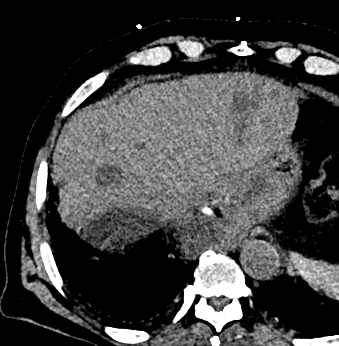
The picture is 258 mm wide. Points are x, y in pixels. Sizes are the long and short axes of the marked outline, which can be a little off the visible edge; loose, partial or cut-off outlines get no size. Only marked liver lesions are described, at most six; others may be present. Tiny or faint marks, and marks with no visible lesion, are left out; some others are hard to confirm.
CT of the liver, axial slice, liver window.
- Findings: At least three marked liver lesions are seen on this slice. (1) Focal lesion in the right lobe, subcapsular, at (117, 225). It is larger on the slices below. (2) Focal lesion in the left lobe, at (244, 106). (3) Lesion, 22 x 18 mm, in the right lobe, at (106, 175).
- Impression: Multiple liver lesions in both lobes.